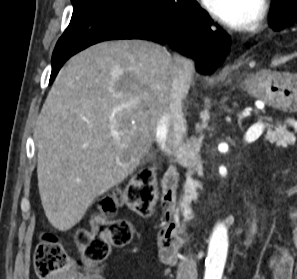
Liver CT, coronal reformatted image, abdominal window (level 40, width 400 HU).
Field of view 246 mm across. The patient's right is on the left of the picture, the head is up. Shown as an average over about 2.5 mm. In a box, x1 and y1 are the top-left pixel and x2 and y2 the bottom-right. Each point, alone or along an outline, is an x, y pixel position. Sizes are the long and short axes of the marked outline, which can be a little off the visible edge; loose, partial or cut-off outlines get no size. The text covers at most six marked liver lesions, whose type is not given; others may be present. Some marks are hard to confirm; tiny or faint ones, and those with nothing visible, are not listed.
Findings: Large hypoattenuating lesion mainly in the right lobe. Its attenuation is about 60 HU; the adjacent liver is about 80 HU. Its outline is notched, as when neighboring lesions touch. It lies at (138, 123).
Conclusion: Large hypoattenuating lesion mainly in the right lobe.